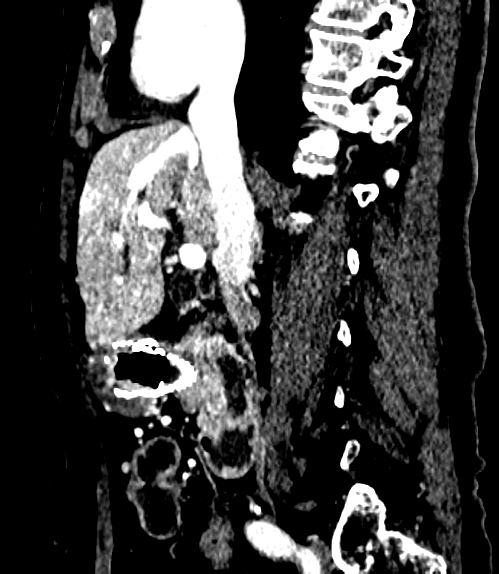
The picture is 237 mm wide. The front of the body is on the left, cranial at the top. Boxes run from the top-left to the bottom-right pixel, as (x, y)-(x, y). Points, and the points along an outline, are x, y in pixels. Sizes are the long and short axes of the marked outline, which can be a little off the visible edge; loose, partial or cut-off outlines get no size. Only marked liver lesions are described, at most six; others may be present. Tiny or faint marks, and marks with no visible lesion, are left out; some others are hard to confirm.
CT of the liver, sagittal reformatted image, liver window, W 200 L 120.
{"findings": "This plane shows a hyperattenuating lesion in the left lobe, subcapsular.", "position": "It lies at (89, 199).", "impression": "Hyperattenuating lesion in the left lobe."}